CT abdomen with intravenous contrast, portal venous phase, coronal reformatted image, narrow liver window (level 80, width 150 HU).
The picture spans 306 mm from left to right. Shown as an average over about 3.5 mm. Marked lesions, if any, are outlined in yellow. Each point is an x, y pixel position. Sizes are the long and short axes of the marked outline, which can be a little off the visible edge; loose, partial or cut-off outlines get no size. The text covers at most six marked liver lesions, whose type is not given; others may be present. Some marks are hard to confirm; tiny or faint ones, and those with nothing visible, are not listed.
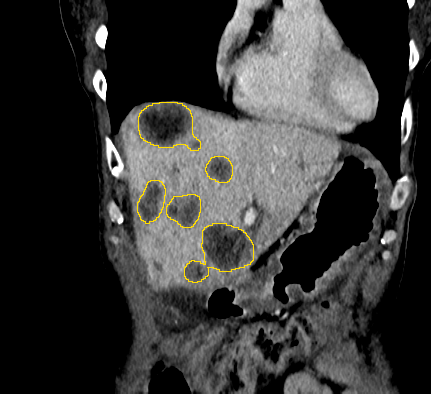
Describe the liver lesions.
This plane shows five marked areas, which belong to three liver lesions. (1a) Poorly enhancing, hypoattenuating part in the liver, 52 by 35 mm overall, at (226, 248). (2) Hypoattenuating lesion, 48 by 33 mm, in the liver, subcapsular, at (166, 124). (1b) Round poorly enhancing, hypoattenuating part, 25 by 24 mm, in the liver, at (185, 210). (1c) 30 by 17 mm hypoattenuating, poorly enhancing part mostly in the right hepatic lobe, at (150, 205). (3) 20 by 18 mm round hypoattenuating, poorly enhancing lesion in the liver, at (219, 168).
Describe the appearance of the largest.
Part 1a measures about 45 HU against about 85 HU in the liver around it. Its outline is notched, as when neighboring lesions touch.